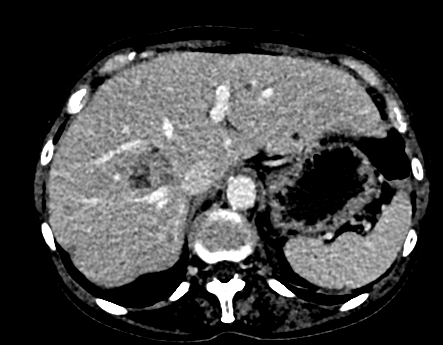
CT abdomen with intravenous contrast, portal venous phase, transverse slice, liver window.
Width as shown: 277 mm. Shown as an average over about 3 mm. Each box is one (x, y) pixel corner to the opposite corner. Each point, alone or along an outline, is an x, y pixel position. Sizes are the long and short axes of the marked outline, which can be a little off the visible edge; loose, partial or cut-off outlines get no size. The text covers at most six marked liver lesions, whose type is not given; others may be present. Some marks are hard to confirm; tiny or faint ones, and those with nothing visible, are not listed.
{"findings": "Two focal liver lesions are marked on this slice. (1) Hypoattenuating lesion mostly in the right hepatic lobe, at (146, 174). (2) 6 mm hypoattenuating focal lesion in the left lobe, within (292, 132) to (299, 140). At this size, lesion 2 is too small to characterize.", "appearance": "Lesion 1 is hypoattenuating to the liver parenchyma by about 30 HU (75 versus 105 HU). It enhances unevenly, from about 40 to 100 HU.", "impression": "Two liver lesions in both lobes on this slice."}